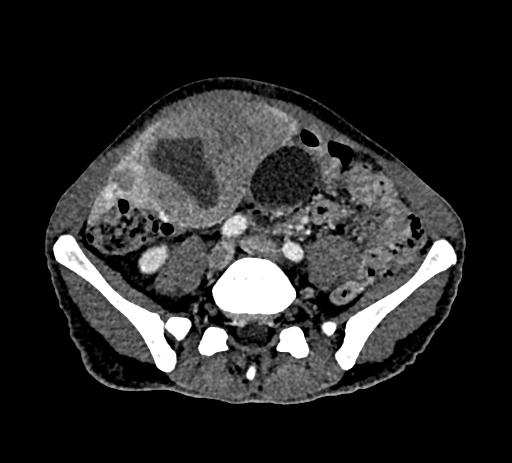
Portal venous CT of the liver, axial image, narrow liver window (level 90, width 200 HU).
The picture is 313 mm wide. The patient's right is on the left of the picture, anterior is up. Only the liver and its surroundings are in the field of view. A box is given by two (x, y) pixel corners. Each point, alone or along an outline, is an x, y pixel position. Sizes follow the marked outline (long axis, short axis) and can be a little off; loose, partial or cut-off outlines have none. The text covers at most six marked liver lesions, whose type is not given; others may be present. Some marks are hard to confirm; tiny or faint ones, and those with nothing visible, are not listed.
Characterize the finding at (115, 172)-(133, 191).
Oval hypoattenuating focal lesion in the right lobe, about 1.3 x 1.0 cm. Its attenuation is about 80 HU; the adjacent liver is about 110 HU.
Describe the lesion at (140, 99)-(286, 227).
Hypoattenuating mass lesion in the liver, about 9.7 x 7.3 cm. Its attenuation is about 70 HU; the adjacent liver is about 90 HU. It enhances only in part, measuring from about 30 to 95 HU.